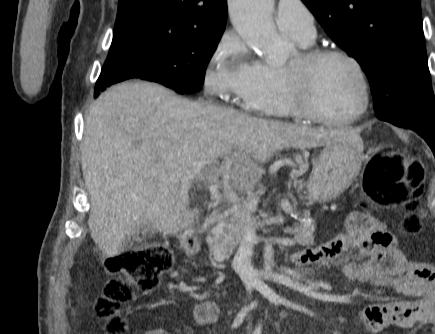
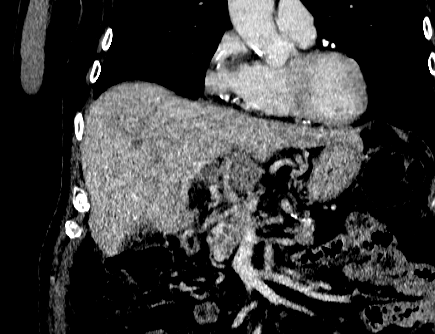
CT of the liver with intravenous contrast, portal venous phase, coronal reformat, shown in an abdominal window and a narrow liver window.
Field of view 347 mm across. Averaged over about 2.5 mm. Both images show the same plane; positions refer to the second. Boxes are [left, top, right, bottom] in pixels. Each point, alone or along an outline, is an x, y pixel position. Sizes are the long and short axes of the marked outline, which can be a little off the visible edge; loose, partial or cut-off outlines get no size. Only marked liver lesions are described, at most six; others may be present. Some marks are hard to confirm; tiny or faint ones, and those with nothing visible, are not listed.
FINDINGS: There is a slightly hypoattenuating lesion mostly in the left hepatic lobe. It measures about 55 HU against about 65 HU in the liver around it. It lies at (245, 172).
Summary: Slightly hypoattenuating lesion mostly in the left hepatic lobe.